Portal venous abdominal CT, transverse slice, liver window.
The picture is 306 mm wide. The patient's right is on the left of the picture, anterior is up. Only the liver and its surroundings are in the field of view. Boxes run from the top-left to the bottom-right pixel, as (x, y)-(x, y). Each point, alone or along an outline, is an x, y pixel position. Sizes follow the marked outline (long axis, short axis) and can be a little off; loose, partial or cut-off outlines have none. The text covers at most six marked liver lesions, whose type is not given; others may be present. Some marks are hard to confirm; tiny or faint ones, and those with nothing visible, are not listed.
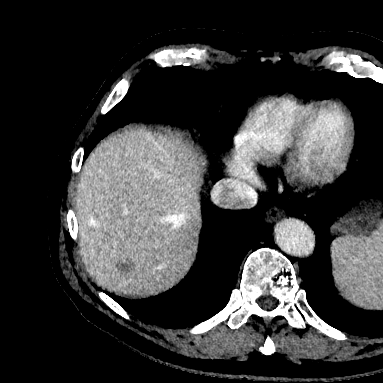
There is an oval hypoattenuating focal lesion in the right hepatic lobe, toward the back, measuring about 1.4 x 1.0 cm. It is hypoattenuating to the liver parenchyma by about 30 HU (70 versus 100 HU). It lies within (116, 261)-(133, 272).